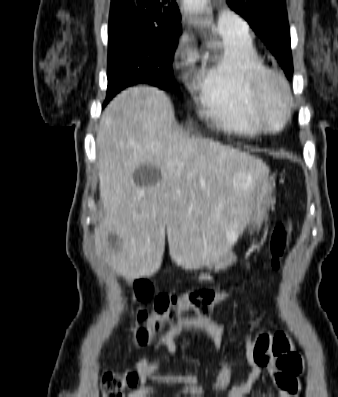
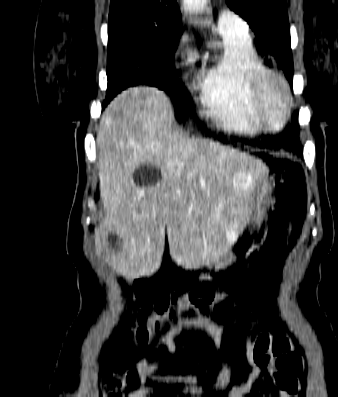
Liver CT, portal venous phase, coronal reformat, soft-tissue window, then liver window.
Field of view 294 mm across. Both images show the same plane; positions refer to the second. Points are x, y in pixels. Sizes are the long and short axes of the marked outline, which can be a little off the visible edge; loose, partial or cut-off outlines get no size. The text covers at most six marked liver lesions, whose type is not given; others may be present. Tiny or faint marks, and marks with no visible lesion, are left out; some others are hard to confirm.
- Findings: Four focal liver lesions are marked on this plane. (1) 25 x 22 mm rounded hypoattenuating lesion in the liver, at (146, 175). (2) Hypoattenuating, poorly enhancing lesion, in the right lobe, at (113, 243). This plane passes near its edge. (3) Hyperattenuating lesion, in the left hepatic lobe, at (240, 180). (4) 12 x 9 mm hyperattenuating lesion in the left liver lobe, at (232, 235).
- Appearance: Lesion 1 is hypoattenuating to the liver parenchyma by about 75 HU (30 versus 105 HU). It is well defined.
- Impression: Multiple liver lesions in both lobes.